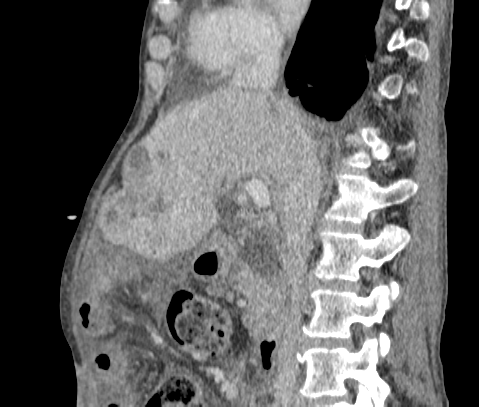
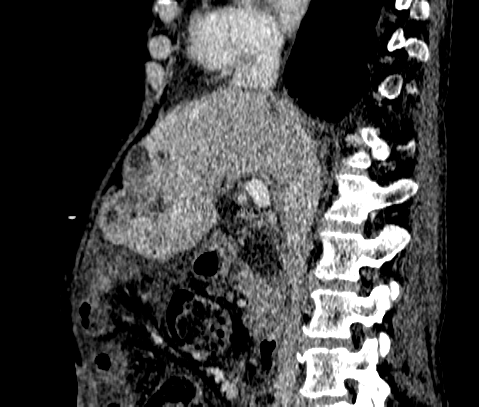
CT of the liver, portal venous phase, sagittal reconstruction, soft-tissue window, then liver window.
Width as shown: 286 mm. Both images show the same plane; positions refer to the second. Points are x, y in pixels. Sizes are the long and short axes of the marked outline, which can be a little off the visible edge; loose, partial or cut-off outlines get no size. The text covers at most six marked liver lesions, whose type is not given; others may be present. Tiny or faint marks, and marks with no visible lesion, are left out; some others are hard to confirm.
- Findings: This plane shows a lobulated hypoattenuating mass in the left hepatic lobe.
- Appearance: It measures about 75 HU against about 100 HU in the liver around it. It is partially enhancing, ranging from about 30 to 105 HU. It may consist of adjoining lesions.
- Position: (137, 202).
- Impression: Lobulated hypoattenuating mass in the left hepatic lobe on this plane.